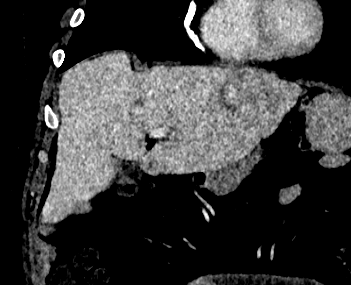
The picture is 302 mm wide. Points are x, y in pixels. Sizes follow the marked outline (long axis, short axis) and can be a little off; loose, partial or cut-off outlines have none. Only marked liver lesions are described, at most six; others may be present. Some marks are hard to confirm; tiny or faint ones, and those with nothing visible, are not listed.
CT of the upper abdomen, coronal reformatted image, liver window, W 160 L 90.
On this image: At least two marked liver lesions are seen on this plane. (1) Heterogeneous lesion, in the left hepatic lobe, at (242, 88). (2) Hypoattenuating focal lesion in the liver, at (138, 102).
IMPRESSION: Multiple liver lesions.